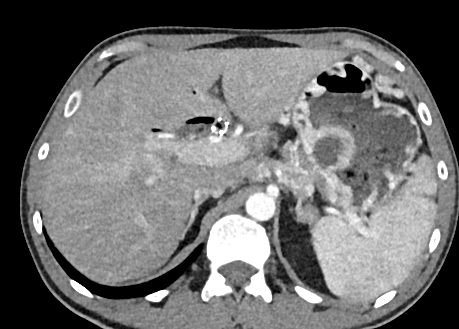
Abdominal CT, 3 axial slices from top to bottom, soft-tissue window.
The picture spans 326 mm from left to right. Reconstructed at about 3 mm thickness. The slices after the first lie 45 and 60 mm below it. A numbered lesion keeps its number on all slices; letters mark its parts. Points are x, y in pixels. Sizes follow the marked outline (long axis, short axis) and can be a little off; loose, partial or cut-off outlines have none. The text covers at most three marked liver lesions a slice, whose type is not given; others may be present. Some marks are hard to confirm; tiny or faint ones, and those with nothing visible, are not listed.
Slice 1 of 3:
(1) Slightly hypoattenuating focal lesion in the right liver lobe, toward the front. It measures about 75 HU against about 90 HU in the liver around it. Location on the image: (114, 105).
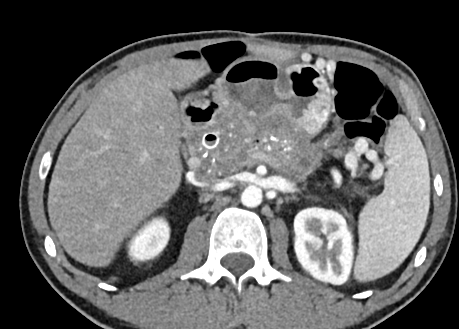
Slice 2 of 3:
No liver lesion is outlined on this slice.
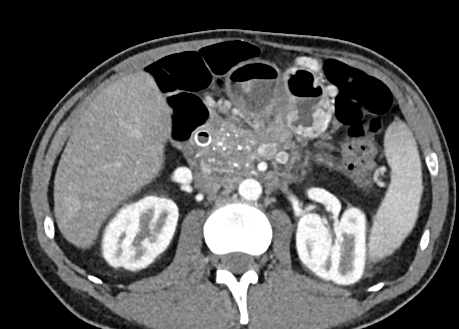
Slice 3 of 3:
(2) A round hyperattenuating lesion is seen in the right hepatic lobe; it measures about 12 by 11 mm on this slice. Its attenuation is about 115 HU; the adjacent liver is about 85 HU. It lies at (73, 204).
Summary: Two marked liver lesions are seen on these slices in the right lobe.